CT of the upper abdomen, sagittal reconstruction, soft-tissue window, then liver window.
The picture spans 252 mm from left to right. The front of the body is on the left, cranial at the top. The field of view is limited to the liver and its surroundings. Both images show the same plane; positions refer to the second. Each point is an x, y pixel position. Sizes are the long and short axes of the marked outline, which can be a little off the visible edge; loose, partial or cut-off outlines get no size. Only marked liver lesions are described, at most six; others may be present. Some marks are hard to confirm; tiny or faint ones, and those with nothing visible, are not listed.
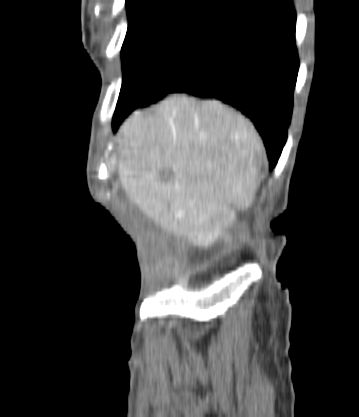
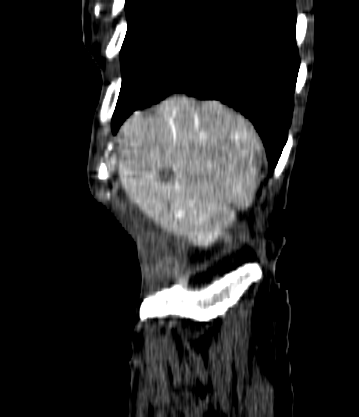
A hypoattenuating lesion is seen in the right liver lobe; it measures about 13 by 11 mm on this plane. It is hypoattenuating to the liver parenchyma by about 50 HU (75 versus 125 HU). Position: (166, 174).